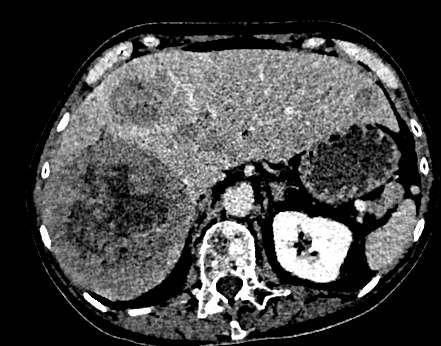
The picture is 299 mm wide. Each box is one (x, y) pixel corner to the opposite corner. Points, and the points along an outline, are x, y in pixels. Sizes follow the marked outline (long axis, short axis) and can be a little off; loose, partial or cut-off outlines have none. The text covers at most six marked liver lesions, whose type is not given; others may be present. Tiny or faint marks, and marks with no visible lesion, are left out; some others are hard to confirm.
Portal venous abdominal CT, axial slice, narrow liver window (level 80, width 150 HU).
Findings: This slice shows four marked areas, which belong to three liver lesions. (1a) Large hypoattenuating part, mainly in the right lobe, at (122, 210). (1b) Large hypoattenuating part, in the liver, at (138, 101). (2) Round hypoattenuating lesion, 18 by 16 mm, in the left hepatic lobe, within (355, 87) to (379, 109). (3) Hypoattenuating lesion in the left hepatic lobe, at (213, 142). Part 1a's attenuation is about 55 HU; the adjacent liver is about 85 HU. It enhances only in part, measuring from about 20 to 75 HU.
IMPRESSION: Multiple liver lesions in both lobes. All are hypoattenuating to the liver.